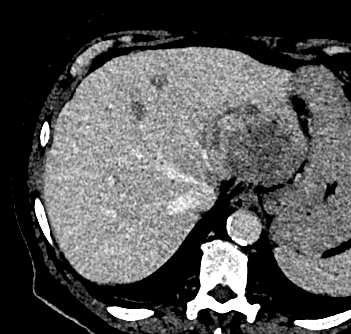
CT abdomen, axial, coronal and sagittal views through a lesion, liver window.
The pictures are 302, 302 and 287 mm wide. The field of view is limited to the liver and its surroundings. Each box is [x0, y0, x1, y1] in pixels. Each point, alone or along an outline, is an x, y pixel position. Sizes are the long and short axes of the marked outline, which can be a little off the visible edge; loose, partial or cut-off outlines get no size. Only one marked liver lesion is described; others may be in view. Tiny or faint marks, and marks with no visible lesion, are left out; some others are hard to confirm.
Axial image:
This slice shows a hypoattenuating focal lesion in the liver, about 17 by 13 mm. It is hypoattenuating to the liver parenchyma by about 40 HU (70 versus 110 HU). Its edge follows 136,101 141,103 145,109 145,113 141,119 137,119 131,113 130,110 131,103.
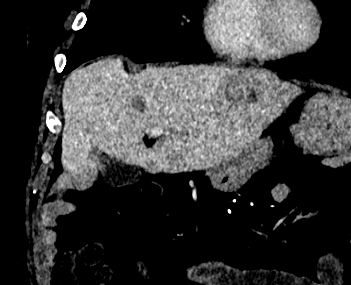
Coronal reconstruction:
15 by 13 mm. Its outline runs through 136,95 139,95 140,97 142,97 145,101 145,106 142,111 135,110 130,105 130,99 135,97.
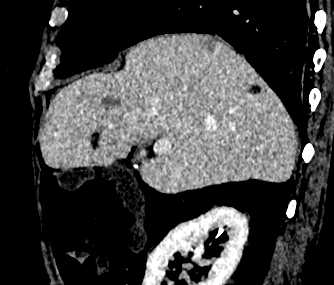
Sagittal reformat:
16 by 13 mm. Its edge follows 108,95 111,95 112,97 119,99 119,104 112,108 111,110 106,110 101,104 102,99 107,97.
Conclusion: The lesion spans 14 mm transverse, 16 mm anteroposterior and 14 mm craniocaudal, volume about 1.5 mL.